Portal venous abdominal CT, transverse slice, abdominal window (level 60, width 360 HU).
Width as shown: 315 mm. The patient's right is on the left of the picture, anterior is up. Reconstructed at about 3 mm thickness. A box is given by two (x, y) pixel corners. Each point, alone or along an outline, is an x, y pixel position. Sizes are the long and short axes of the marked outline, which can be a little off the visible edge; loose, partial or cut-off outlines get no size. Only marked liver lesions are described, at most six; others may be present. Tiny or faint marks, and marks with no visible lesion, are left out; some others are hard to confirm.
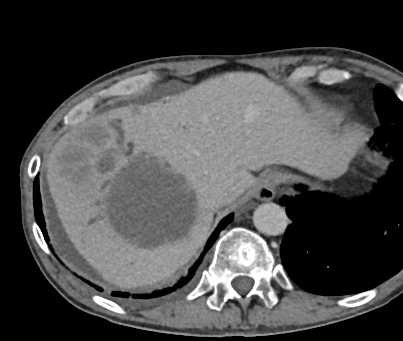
Findings: This slice shows at least two marked areas that join into one lesion outside it. (1a) Round hypoattenuating part, 76 by 68 mm, mostly in the right hepatic lobe, within (104, 152)-(197, 247). (1b) Hypoattenuating part, 51 by 38 mm, in the right lobe, within (58, 124)-(115, 181). Part 1a's attenuation is about 30 HU; the adjacent liver is about 90 HU.